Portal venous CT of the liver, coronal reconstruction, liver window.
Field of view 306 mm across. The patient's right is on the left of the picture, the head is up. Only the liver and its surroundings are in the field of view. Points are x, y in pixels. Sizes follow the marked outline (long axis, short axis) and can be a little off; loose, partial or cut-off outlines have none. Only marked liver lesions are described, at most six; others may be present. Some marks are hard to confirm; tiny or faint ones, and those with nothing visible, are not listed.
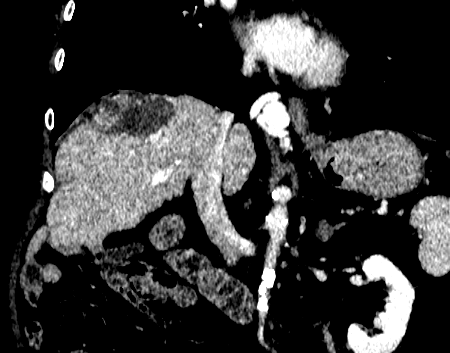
FINDINGS: A hypoattenuating mass lesion is seen in the right liver lobe, subcapsular. Its attenuation is about 55 HU; the adjacent liver is about 120 HU. It is partially enhancing, ranging from about 30 to 90 HU. Location on the image: (140, 114).
Impression: Hypoattenuating mass lesion in the right liver lobe.